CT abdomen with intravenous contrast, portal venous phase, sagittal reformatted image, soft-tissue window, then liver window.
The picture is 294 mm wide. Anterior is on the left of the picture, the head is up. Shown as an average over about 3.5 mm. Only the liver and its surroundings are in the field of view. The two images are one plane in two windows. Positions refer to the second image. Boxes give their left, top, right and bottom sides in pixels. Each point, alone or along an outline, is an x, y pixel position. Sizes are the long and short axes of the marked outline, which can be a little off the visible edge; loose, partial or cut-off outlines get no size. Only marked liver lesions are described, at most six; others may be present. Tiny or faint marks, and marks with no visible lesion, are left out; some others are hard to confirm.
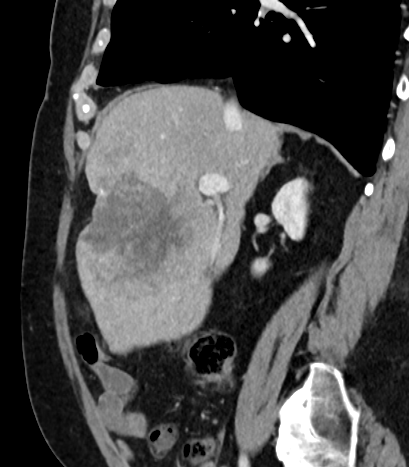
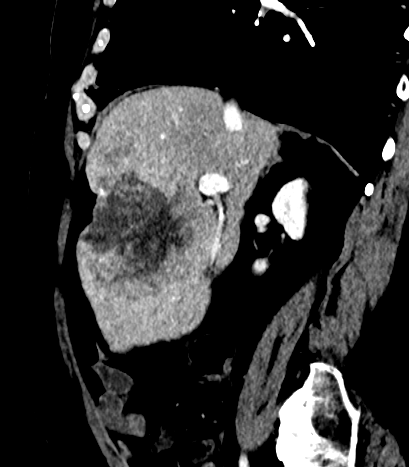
On this image: One marked liver lesion appears as two separate parts on this plane. (1a) 95 by 94 mm hypoattenuating part in the liver, outline (128, 170) (162, 191) (184, 186) (195, 198) (201, 216) (196, 234) (200, 249) (190, 257) (182, 279) (172, 281) (159, 293) (141, 294) (135, 300) (117, 297) (98, 286) (90, 264) (103, 259) (82, 240) (103, 197) (95, 187) (96, 179) (104, 174) (117, 177). (1b) Hypoattenuating part in the left liver lobe, at (111, 160). Part 1a measures about 60 HU against about 100 HU in the liver around it. It enhances only in part, measuring from about 25 to 95 HU.